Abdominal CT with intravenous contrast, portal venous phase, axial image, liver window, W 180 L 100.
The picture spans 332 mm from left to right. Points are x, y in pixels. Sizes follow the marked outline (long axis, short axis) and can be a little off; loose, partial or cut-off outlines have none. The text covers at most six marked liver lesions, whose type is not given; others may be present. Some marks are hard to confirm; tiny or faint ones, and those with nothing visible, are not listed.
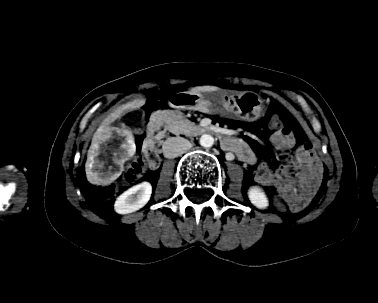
- Findings: Hypoattenuating lesion in the right liver lobe, about 46 by 32 mm.
- Appearance: It measures about 70 HU against about 100 HU in the liver around it. It enhances unevenly, from about 40 to 120 HU.
- Impression: Hypoattenuating lesion in the right liver lobe, up to 4.6 cm here.